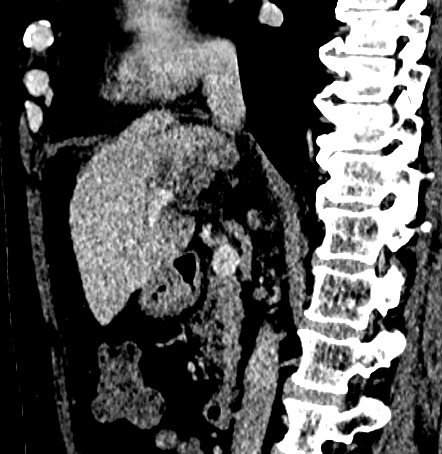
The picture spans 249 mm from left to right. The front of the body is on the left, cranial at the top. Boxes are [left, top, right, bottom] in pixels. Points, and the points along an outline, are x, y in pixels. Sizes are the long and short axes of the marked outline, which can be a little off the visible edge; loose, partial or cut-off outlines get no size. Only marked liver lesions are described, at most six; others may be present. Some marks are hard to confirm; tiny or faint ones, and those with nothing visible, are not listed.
CT abdomen, sagittal reformatted image, liver window, W 160 L 80.
FINDINGS: This plane shows a lobulated hypoattenuating mass lesion in the left lobe, subcapsular. Its attenuation is about 60 HU; the adjacent liver is about 90 HU. It is heterogeneous, ranging from about 25 to 115 HU. It may consist of adjoining lesions. Location on the image: (175, 182).
Conclusion: Lobulated hypoattenuating mass lesion in the left lobe.